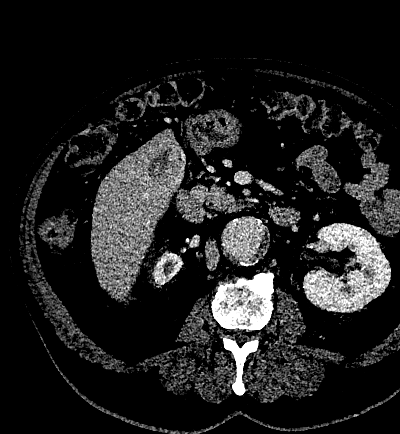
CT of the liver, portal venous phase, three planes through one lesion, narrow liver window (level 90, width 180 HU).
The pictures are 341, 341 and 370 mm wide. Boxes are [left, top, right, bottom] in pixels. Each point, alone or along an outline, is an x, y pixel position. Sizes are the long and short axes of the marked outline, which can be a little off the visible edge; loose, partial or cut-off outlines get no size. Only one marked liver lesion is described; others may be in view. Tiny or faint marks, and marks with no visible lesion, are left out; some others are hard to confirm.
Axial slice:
There is a hypoattenuating mass lesion in the liver. It is hypoattenuating to the liver parenchyma by about 20 HU (75 versus 95 HU). Position: (167, 165).
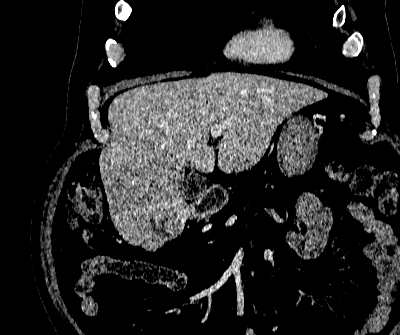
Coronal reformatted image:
28 by 26 mm. Its outline runs through 163,207 170,207 174,209 181,220 181,227 179,232 168,237 161,237 155,234 150,228 149,224 155,211.
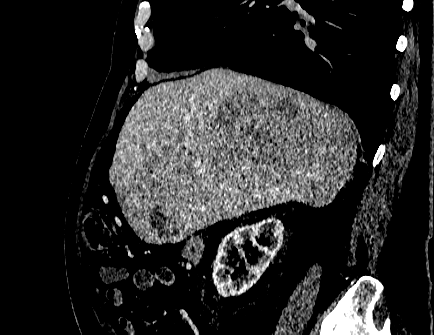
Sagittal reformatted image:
Location on the image: (165, 221).
Impression: Hypoattenuating mass lesion in the liver.